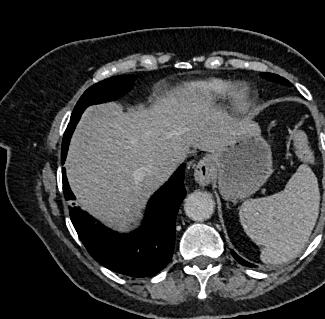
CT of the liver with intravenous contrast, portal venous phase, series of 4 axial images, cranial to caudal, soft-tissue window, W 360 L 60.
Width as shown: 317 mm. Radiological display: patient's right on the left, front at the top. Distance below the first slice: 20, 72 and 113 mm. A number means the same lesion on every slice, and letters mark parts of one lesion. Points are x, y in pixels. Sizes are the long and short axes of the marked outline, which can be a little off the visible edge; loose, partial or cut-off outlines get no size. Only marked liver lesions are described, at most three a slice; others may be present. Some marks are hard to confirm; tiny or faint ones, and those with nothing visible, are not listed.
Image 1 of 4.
(1) This slice shows a slightly hypoattenuating lesion in the right lobe, toward the front. This slice passes near its upper end. It lies at (101, 113).
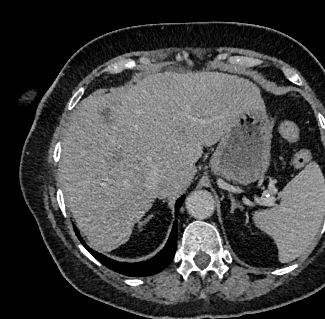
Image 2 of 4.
At least two marked liver lesions are seen on this slice. (1) Hypoattenuating, poorly enhancing focal lesion in the liver, at (107, 114). (2) Hypoattenuating lesion in the right hepatic lobe, at (115, 157). Lesion 1's attenuation is about 45 HU; the adjacent liver is about 80 HU.
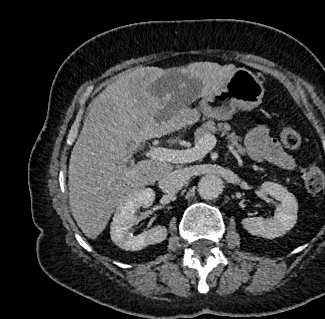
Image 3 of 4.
This slice shows at least two marked liver lesions. (3) Large hypoattenuating lesion mostly in the left hepatic lobe, at (172, 93). (4) Hypoattenuating lesion, in the liver, at (138, 124).
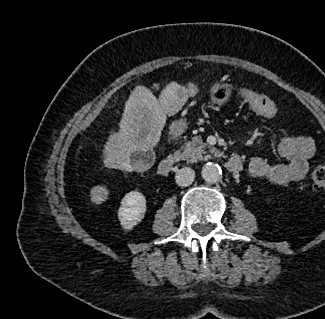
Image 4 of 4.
(5) Hypoattenuating mass lesion in the liver, about 42 by 32 mm. It measures about 65 HU against about 85 HU in the liver around it.
Summary: Five marked liver lesions are seen on these slices in both lobes.